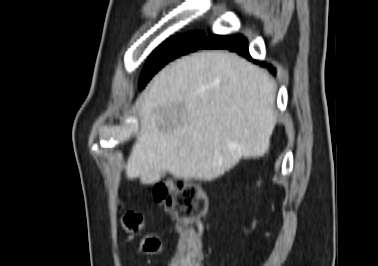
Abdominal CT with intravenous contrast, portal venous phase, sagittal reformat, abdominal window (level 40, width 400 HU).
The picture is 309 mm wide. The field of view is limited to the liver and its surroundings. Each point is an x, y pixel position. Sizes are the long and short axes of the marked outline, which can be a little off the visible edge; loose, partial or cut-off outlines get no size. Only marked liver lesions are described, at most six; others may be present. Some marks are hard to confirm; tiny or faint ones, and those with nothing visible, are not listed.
- Findings: A hypoattenuating mass lesion is seen in the right lobe; it measures about 32 by 27 mm on this plane.
- Appearance: It is hypoattenuating to the liver parenchyma by about 35 HU (80 versus 115 HU).
- Impression: Hypoattenuating mass lesion in the right lobe, 3.2 cm on this plane.